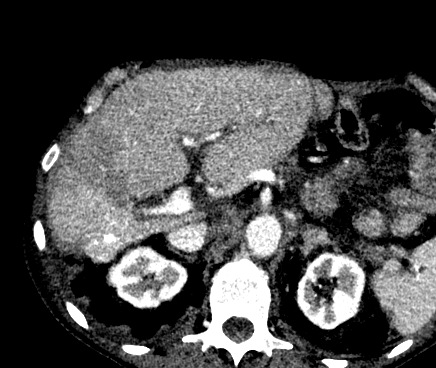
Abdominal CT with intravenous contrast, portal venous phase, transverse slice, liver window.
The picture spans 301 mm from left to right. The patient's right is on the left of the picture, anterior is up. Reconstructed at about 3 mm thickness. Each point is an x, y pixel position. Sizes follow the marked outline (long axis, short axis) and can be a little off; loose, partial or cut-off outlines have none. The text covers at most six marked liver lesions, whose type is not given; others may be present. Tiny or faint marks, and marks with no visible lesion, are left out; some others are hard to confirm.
- Findings: Hypoattenuating mass lesion in the right lobe.
- Appearance: It is hypoattenuating to the liver parenchyma by about 20 HU (85 versus 105 HU).
- Position: (94, 159).
- Impression: Hypoattenuating mass lesion in the right lobe on this slice.